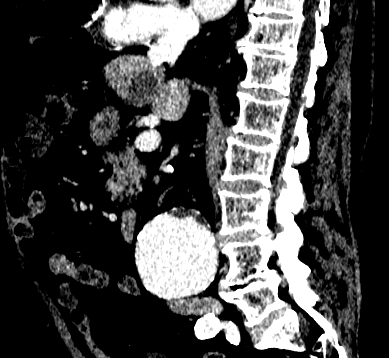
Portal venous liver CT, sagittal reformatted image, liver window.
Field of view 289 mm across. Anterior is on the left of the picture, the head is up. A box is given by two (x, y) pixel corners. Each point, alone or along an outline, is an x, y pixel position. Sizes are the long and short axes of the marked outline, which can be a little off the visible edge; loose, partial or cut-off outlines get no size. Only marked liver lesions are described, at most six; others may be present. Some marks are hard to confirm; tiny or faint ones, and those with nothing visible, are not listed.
Findings: This plane shows a hypoattenuating, poorly enhancing mass lesion in the left lobe, subcapsular, about 3.0 x 2.5 cm. Its attenuation is about 55 HU; the adjacent liver is about 95 HU. Its bounding box is (122, 69)-(157, 105).
Conclusion: Hypoattenuating, poorly enhancing mass lesion in the left lobe, up to 3.0 cm here.